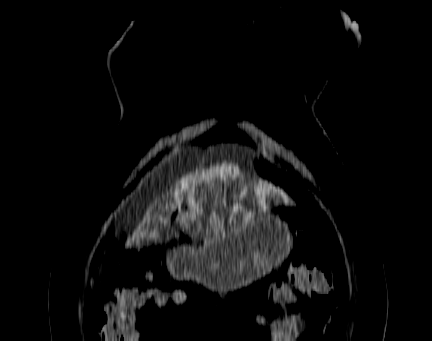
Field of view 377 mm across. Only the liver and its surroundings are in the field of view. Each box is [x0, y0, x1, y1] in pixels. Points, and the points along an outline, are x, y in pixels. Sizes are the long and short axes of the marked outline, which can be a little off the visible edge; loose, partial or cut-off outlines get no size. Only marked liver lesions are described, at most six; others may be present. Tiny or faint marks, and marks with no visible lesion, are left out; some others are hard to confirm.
Portal venous CT of the liver, coronal reformatted image, liver window.
Findings: There is a large lobulated mass lesion in the left hepatic lobe. Its outline is notched, as when neighboring lesions touch. Position: (224, 204).
Impression: Large lobulated mass lesion in the left hepatic lobe.